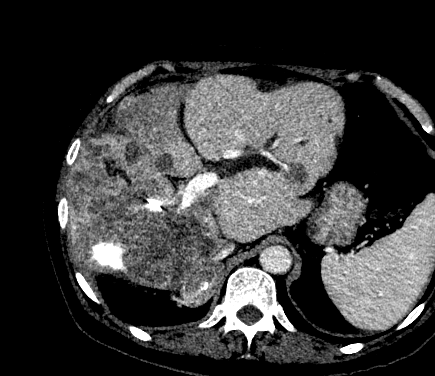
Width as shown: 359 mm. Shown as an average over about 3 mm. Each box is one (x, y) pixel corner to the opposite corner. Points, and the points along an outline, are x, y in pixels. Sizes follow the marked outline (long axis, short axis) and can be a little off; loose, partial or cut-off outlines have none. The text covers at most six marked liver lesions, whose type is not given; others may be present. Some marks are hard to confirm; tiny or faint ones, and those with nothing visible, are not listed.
CT of the liver, portal venous phase, axial image, liver window, W 200 L 100.
This slice shows at least four marked areas, which belong to at least three liver lesions. (1a) Large heterogeneous part, mostly in the right hepatic lobe, at (123, 223). (1b) 22 by 18 mm poorly enhancing, hypoattenuating part mostly in the right hepatic lobe, outline 130,141 136,141 144,145 147,149 147,153 132,165 128,165 125,162 123,156 124,148 126,144. (2) Hypoattenuating focal lesion, 20 by 18 mm, in the left liver lobe, outline 292,163 301,164 304,167 307,173 307,179 305,182 301,184 296,184 289,182 286,178 285,175 288,166. (3) Round hypoattenuating, poorly enhancing focal lesion, 16 by 15 mm, in the liver, outline 164,153 168,154 172,159 172,166 168,171 160,171 157,169 155,165 156,158. Part 1a's outline is notched, as when neighboring lesions touch. It contains markedly hyperattenuating material (over 300 HU) at (110, 255).